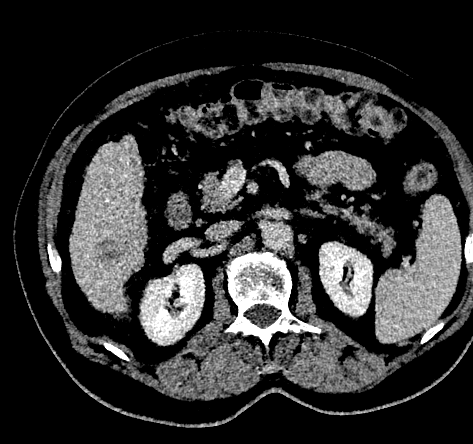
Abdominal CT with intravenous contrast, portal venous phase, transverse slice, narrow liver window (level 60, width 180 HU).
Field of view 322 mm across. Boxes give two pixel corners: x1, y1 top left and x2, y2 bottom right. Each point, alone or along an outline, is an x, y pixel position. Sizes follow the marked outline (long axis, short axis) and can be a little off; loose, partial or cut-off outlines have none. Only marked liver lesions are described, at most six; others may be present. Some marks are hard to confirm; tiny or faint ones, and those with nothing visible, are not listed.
There is a hypoattenuating focal lesion in the right hepatic lobe. It is hypoattenuating to the liver parenchyma by about 25 HU (60 versus 85 HU). It lies at (110, 249).